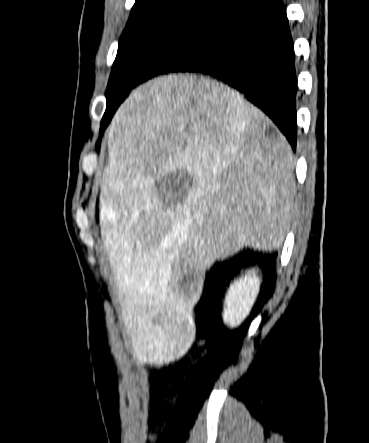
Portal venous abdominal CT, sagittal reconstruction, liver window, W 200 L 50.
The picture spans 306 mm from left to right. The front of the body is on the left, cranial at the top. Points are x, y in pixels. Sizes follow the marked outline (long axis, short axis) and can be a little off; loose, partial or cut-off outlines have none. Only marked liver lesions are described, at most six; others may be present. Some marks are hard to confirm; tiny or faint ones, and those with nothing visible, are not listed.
This plane shows at least four marked liver lesions. (1) Large lesion with heterogeneous enhancement, in the right hepatic lobe, at (173, 137). (2) Poorly enhancing, hypoattenuating mass, 31 x 24 mm, in the right lobe, at (186, 283). (3) Rounded hypoattenuating lesion, 11 x 11 mm, in the right hepatic lobe, posteriorly, abutting the liver capsule, at (270, 131). (4) Oval hypoattenuating lesion in the right lobe, at (157, 320). Only its margin lies in this plane.